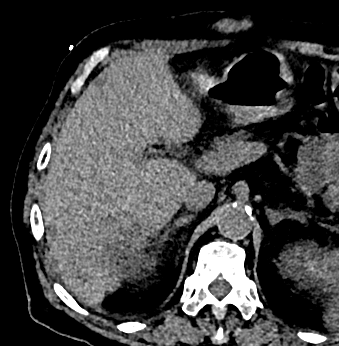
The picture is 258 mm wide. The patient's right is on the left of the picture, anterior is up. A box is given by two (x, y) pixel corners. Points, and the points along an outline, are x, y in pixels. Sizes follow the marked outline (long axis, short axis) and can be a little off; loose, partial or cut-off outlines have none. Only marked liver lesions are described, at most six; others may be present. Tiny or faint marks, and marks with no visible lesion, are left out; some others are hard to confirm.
CT abdomen, axial slice, liver window.
Findings: Lesion in the right lobe, posteriorly. It is larger on the slices above. It lies at (124, 254).
Impression: Lesion in the right lobe on this slice.